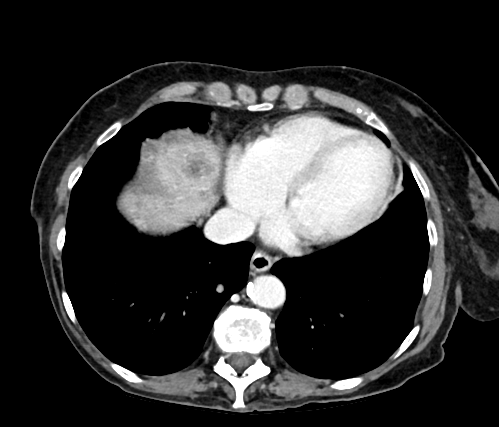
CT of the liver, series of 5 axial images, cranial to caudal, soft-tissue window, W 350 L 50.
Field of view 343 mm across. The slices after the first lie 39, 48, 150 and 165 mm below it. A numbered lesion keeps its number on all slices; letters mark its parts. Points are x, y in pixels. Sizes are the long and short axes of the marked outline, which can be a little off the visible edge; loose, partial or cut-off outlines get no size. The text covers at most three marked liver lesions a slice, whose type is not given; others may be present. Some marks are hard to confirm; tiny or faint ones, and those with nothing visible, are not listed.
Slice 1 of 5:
Two marked liver lesions are seen on this slice. (1) Hypoattenuating lesion, mostly in the left hepatic lobe, at (194, 165). This slice passes near its upper end. (2) Hypoattenuating focal lesion, 6 mm, in the liver, at (203, 194). At this size, lesion 2 is too small to characterize. Lesion 1's attenuation is about 85 HU; the adjacent liver is about 125 HU. It is heterogeneous, ranging from about 50 to 110 HU.
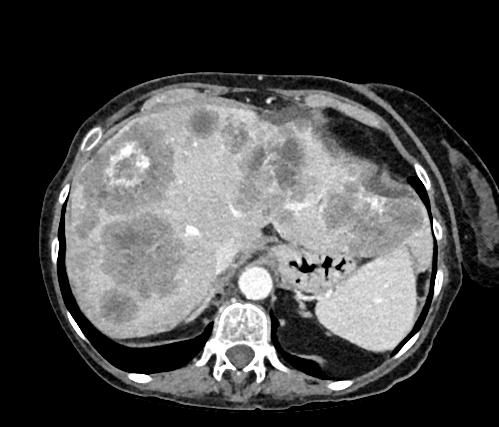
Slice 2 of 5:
This slice shows four marked areas that join into one lesion outside it. (1a) Hypoattenuating part, 136 x 65 mm overall, mainly in the right lobe, at (142, 253). (1b) Large lobulated hypoattenuating part in the left lobe, at (274, 180). (1c) Large hypoattenuating part, in the left lobe, at (369, 210). Part 1a is hypoattenuating to the liver parenchyma by about 45 HU (85 versus 130 HU). Its attenuation is heterogeneous, from about 50 to 145 HU.
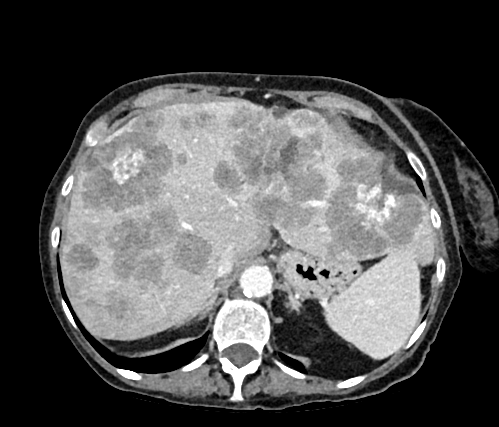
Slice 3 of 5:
This slice shows seven marked areas, which belong to three liver lesions. (1a) Large hypoattenuating part, mainly in the left lobe, at (271, 159). (1b) Hypoattenuating part mainly in the right lobe, 118 x 73 mm overall, at (127, 171). (3) 23 x 19 mm hypoattenuating lesion in the right liver lobe, at (80, 256). Part 1a measures about 95 HU against about 135 HU in the liver around it. Its attenuation is heterogeneous, from about 50 to 155 HU.
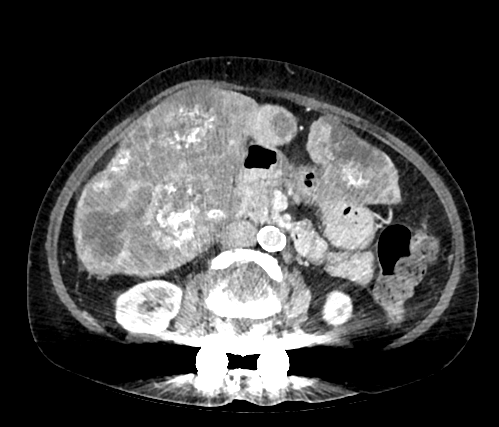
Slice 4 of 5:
This slice shows three marked areas that join into one lesion outside it. (1a) 145 x 90 mm heterogeneous part in the liver, abutting the liver capsule, at (166, 195). (1b) Hypoattenuating part, 66 x 47 mm, in the left liver lobe, at (357, 171). (1c) 19 x 17 mm rounded hypoattenuating part in the left hepatic lobe, abutting the liver capsule, at (283, 125). Part 1a is heterogeneous, ranging from about 50 to 185 HU. It contains markedly hyperattenuating material (over 300 HU).
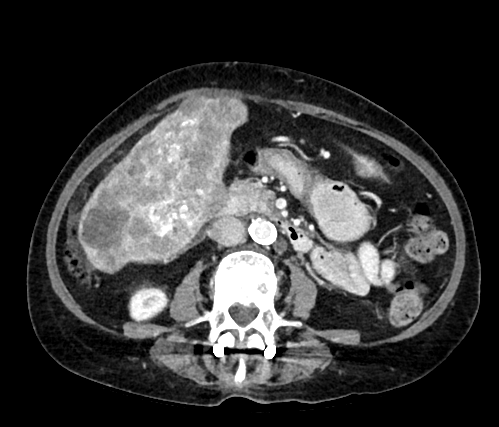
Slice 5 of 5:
This slice shows two marked areas that join into one lesion outside it. (1a) Large heterogeneous part in the liver, at (181, 160). (1b) Hypoattenuating part in the left hepatic lobe, at (367, 167). Part 1a's attenuation is heterogeneous, from about 40 to 175 HU. It may consist of adjoining lesions.
Impression: Marked liver lesions in both lobes, with areas that join one another between slices.